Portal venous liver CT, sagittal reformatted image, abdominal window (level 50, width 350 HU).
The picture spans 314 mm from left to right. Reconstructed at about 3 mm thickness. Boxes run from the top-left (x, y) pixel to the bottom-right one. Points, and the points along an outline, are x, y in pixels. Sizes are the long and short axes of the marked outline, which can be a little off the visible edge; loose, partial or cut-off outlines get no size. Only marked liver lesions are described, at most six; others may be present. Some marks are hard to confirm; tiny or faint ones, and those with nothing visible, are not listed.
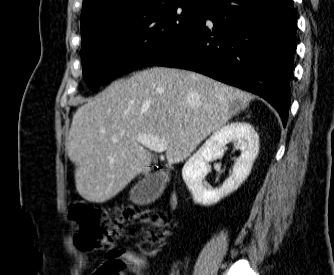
- Findings: Poorly enhancing, hypoattenuating focal lesion in the right lobe, toward the back, subcapsular, about 15 x 12 mm.
- Appearance: Its attenuation is about 40 HU; the adjacent liver is about 90 HU.
- Position: It lies within (229, 99) to (242, 112).
- Impression: Poorly enhancing, hypoattenuating focal lesion in the right lobe, 1.5 cm on this plane.